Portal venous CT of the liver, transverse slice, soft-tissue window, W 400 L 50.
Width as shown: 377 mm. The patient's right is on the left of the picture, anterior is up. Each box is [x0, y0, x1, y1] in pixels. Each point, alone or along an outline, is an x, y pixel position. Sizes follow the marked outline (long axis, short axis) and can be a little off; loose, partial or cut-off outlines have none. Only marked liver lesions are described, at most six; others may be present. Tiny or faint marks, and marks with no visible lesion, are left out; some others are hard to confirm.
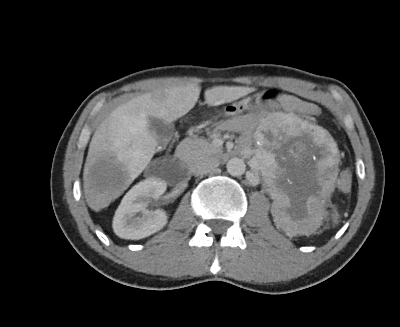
FINDINGS: This slice shows two marked liver lesions. (1) 43 x 40 mm rounded poorly enhancing, hypoattenuating mass in the right lobe, outline 96,151 107,151 112,153 116,159 123,165 126,170 128,175 128,179 125,184 118,190 111,193 92,193 88,190 86,185 86,169 91,154. (2) Focal lesion in the liver, at (160, 96). It is larger on the slices above. Lesion 1 measures about 45 HU against about 90 HU in the liver around it.
Summary: Two liver lesions, the largest 4.3 cm on this slice.